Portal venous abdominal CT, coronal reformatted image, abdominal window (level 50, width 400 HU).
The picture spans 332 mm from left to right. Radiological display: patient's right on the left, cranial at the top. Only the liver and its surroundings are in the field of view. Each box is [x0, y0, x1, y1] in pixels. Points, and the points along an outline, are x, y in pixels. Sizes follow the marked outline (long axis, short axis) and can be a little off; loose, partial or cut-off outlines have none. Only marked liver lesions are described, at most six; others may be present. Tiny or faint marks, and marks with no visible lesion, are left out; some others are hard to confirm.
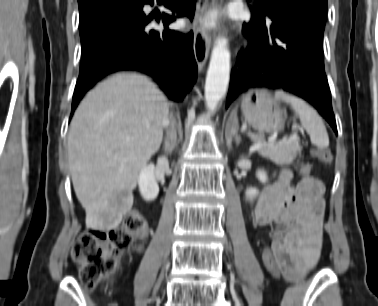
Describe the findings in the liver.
This plane shows a hypoattenuating lesion in the right hepatic lobe.
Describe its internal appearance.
It is hypoattenuating to the liver parenchyma by about 30 HU (80 versus 110 HU). It could be a cluster of lesions or two adjacent lesions that have merged.
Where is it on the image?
It lies at (118, 197).